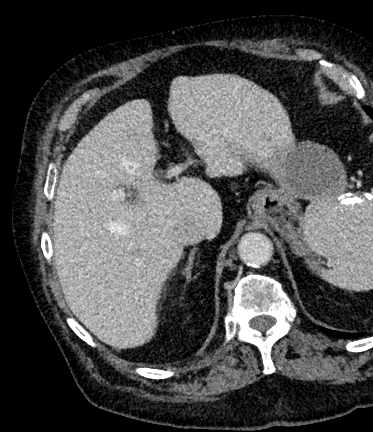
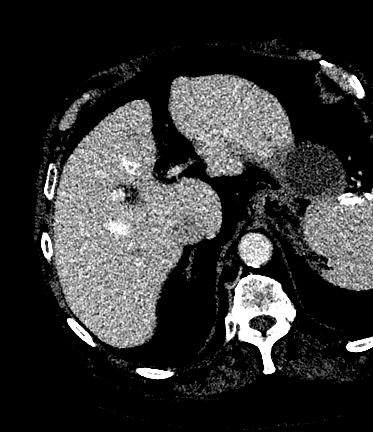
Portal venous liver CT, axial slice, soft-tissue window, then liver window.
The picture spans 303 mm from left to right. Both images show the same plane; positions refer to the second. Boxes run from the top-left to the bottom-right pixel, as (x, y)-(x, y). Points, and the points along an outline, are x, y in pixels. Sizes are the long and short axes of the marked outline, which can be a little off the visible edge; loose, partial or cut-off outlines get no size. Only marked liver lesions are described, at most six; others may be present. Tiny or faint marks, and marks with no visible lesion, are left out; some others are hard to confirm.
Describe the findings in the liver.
This slice shows a hypoattenuating, poorly enhancing lesion in the left hepatic lobe, abutting the liver capsule, about 5.5 x 4.3 cm.
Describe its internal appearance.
It measures about 45 HU against about 120 HU in the liver around it.
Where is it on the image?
Its edge follows (306, 143) (317, 143) (328, 149) (335, 158) (336, 163) (340, 169) (341, 180) (339, 184) (336, 188) (326, 194) (306, 195) (294, 191) (278, 176) (276, 172) (276, 162) (283, 153) (290, 151) (296, 147) (300, 147).